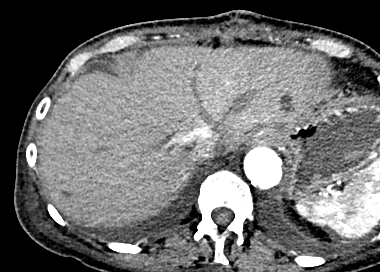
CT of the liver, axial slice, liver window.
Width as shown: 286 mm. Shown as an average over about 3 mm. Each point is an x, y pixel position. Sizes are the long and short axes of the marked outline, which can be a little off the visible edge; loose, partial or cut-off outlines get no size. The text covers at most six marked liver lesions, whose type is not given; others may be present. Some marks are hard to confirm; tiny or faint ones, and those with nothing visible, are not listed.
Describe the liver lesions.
This slice shows at least two marked liver lesions. (1) Hypoattenuating lesion, 1.2 x 0.8 cm, in the left hepatic lobe, at (286, 100). (2) 0.7 x 0.5 cm hypoattenuating lesion in the right liver lobe, posteriorly, at (67, 194).
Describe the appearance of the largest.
Lesion 1's attenuation is about 20 HU; the adjacent liver is about 70 HU.